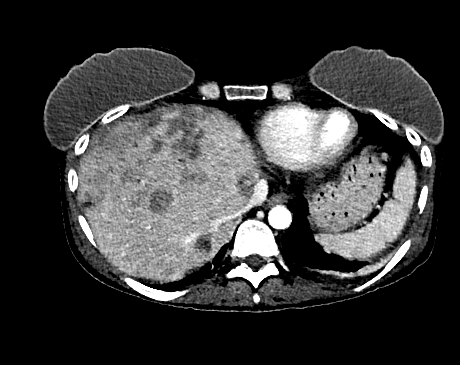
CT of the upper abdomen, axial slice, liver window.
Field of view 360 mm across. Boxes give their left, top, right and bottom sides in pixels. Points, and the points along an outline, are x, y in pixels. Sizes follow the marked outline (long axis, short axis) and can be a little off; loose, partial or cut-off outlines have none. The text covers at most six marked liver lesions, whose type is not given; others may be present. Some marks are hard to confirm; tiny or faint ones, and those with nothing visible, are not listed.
FINDINGS: There are at least five marked areas on this slice; they are parts of at least three liver lesions. (1a) Large hypoattenuating part in the liver, at (181, 130). (1b) 21 by 18 mm rounded hypoattenuating part in the right hepatic lobe, within left=148, top=189, right=172, bottom=212. (1c) 18 by 14 mm ovoid hypoattenuating part in the liver, within left=237, top=173, right=255, bottom=195. (2) Round hypoattenuating lesion, 16 by 14 mm, in the liver, within left=195, top=234, right=211, bottom=253. (3) Hypoattenuating lesion, in the right lobe, at (88, 203). Part 1a is hypoattenuating to the liver parenchyma by about 25 HU (70 versus 95 HU). It could be a cluster of lesions or two adjacent lesions that have merged.
Summary: Multiple liver lesions. All are hypoattenuating to the liver.